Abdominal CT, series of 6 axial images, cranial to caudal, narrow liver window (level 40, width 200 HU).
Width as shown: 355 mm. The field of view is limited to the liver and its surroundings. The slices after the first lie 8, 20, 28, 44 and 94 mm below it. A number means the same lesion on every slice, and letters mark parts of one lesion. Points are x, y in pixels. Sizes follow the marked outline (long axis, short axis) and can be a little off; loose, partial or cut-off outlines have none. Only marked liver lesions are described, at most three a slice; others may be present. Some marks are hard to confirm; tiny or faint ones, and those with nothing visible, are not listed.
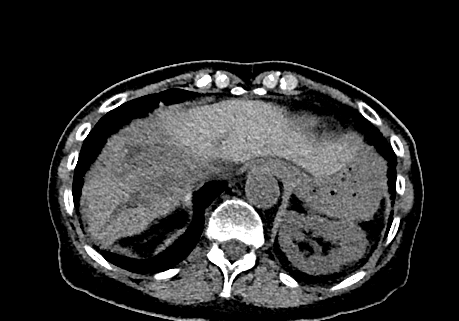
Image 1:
(1) There is a lesion mostly in the right hepatic lobe. Its outline is notched, as when neighboring lesions touch. Location on the image: (152, 161).
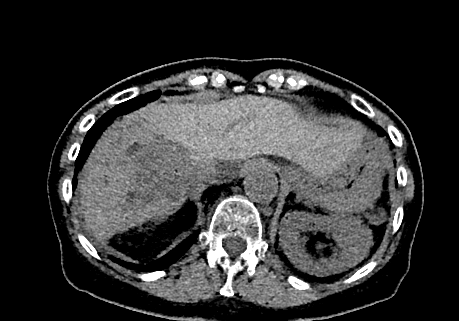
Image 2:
(1) A mass is seen mostly in the right hepatic lobe. Position: (155, 168).
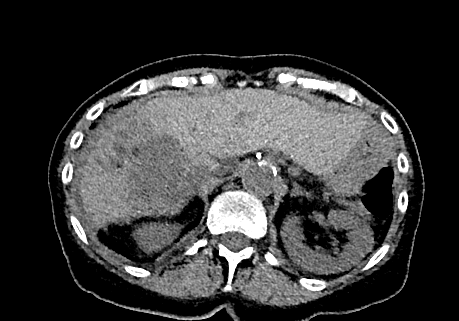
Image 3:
(1) Large mass mainly in the right lobe. Position: (154, 165).
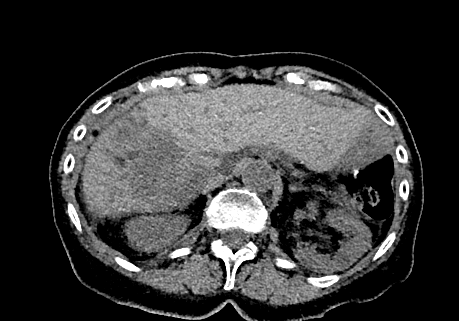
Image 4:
(1) This slice shows a large lesion mainly in the right lobe. Position: (150, 160).
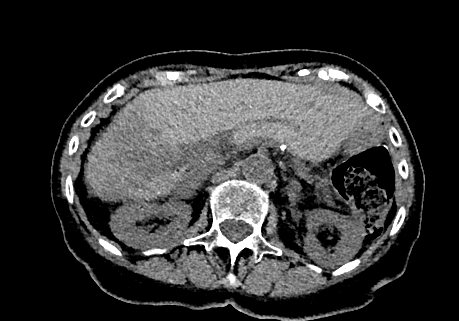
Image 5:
(1) Lobulated lesion mainly in the right lobe. Its outline is notched, as when neighboring lesions touch. Location on the image: (149, 164).
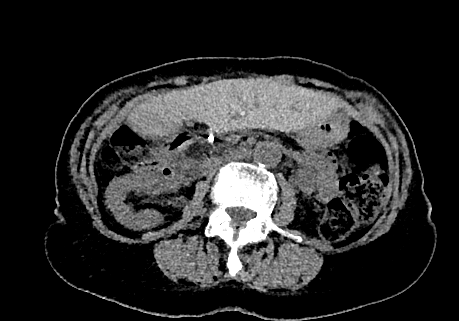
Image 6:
No liver lesion is outlined on this slice.
Summary: These slices show one marked liver lesion in the right lobe.